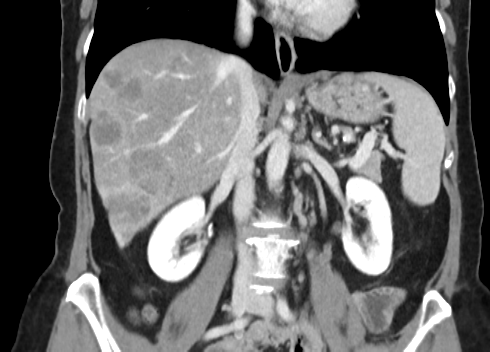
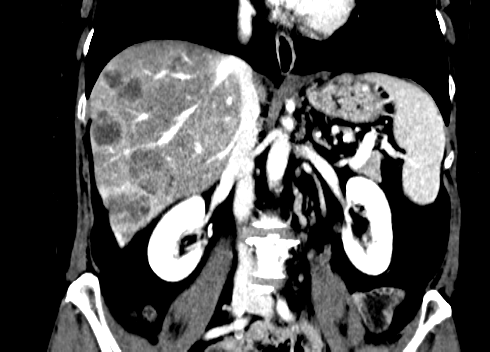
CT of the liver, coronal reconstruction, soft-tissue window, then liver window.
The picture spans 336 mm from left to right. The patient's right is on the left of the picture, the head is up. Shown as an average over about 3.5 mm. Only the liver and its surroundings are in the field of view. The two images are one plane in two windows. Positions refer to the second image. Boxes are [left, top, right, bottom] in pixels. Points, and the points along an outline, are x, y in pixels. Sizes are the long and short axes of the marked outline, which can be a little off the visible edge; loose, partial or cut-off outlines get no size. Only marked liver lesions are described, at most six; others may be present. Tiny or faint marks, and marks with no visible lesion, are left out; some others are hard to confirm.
{"findings": "This plane shows at least three marked liver lesions. (1) Large slightly hypoattenuating mass in the right lobe, subcapsular, at (151, 172). (2) 2.5 x 2.2 cm rounded hypoattenuating focal lesion in the right lobe, subcapsular, within [91, 112, 122, 145]. (3) 3.0 x 1.7 cm ovoid hypoattenuating lesion in the right hepatic lobe, within [103, 70, 141, 100].", "appearance": "Lesion 1 is hypoattenuating to the liver parenchyma by about 15 HU (85 versus 100 HU). It could be a cluster of lesions or two adjacent lesions that have merged.", "impression": "Multiple liver lesions in the right lobe. All are hypoattenuating to the liver."}